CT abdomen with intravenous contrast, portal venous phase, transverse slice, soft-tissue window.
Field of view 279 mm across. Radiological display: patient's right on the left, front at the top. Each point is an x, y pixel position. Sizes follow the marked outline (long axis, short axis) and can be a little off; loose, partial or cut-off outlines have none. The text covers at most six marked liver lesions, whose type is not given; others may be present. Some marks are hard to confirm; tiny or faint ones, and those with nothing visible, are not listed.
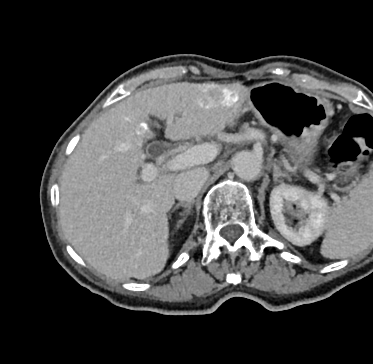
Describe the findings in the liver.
Hyperattenuating lesion mostly in the left hepatic lobe, about 3.0 x 1.8 cm.
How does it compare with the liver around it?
It measures about 130 HU against about 105 HU in the liver around it. Its attenuation is heterogeneous, from about 100 to 195 HU.